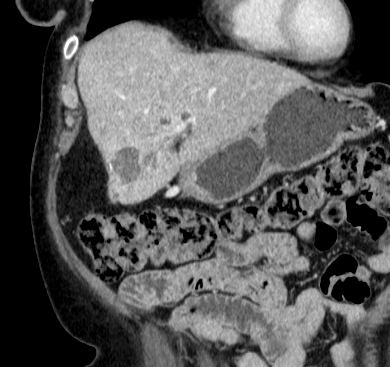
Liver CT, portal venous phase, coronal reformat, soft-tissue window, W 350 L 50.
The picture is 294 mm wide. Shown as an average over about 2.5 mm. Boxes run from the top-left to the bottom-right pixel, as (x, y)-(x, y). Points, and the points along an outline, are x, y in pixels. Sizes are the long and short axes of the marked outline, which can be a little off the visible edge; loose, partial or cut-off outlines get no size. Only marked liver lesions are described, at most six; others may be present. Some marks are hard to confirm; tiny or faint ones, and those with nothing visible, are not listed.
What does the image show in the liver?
Two marked liver lesions are seen on this plane. (1) 28 by 26 mm round hypoattenuating, poorly enhancing lesion in the right hepatic lobe, within (110, 147)-(145, 183). (2) Hypoattenuating lesion in the liver, at (163, 121).
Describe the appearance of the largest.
Lesion 1 is hypoattenuating to the liver parenchyma by about 65 HU (55 versus 120 HU). It is well circumscribed.